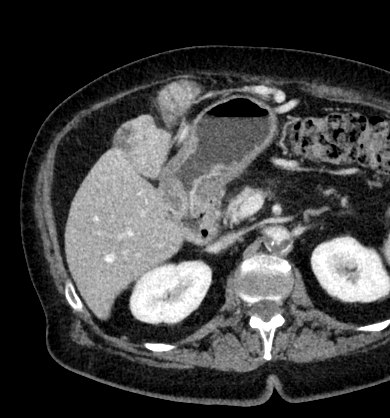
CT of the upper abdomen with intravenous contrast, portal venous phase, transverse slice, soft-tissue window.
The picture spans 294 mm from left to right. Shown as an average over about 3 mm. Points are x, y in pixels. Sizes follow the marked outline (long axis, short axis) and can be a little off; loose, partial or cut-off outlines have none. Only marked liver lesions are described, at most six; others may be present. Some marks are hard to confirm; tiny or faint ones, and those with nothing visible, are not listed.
This slice shows a poorly enhancing, hypoattenuating focal lesion in the right hepatic lobe, anteriorly, subcapsular. This slice passes near its lower end. Its attenuation is about 55 HU; the adjacent liver is about 125 HU. It is well circumscribed. Location on the image: (124, 140).